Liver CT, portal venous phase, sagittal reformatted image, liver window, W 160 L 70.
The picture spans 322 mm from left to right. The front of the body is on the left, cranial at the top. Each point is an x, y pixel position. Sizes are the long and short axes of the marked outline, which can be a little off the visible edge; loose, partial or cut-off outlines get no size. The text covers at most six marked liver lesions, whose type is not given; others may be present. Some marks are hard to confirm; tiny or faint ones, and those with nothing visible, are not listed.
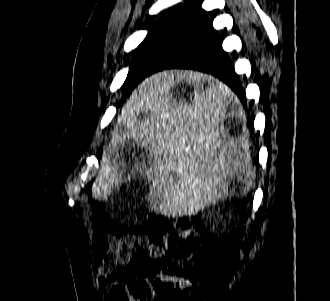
FINDINGS: This plane shows at least eight marked areas, which belong to at least six liver lesions. (1) Lobulated hypoattenuating, poorly enhancing lesion in the right liver lobe, at (131, 156). (2a) Hypoattenuating part, 42 by 20 mm, in the right liver lobe, toward the back, at (232, 125). (3) 26 by 24 mm rounded hypoattenuating lesion in the right hepatic lobe, at (183, 91). (2b) Ovoid hypoattenuating part, 28 by 18 mm, in the right hepatic lobe, posteriorly, at (237, 182). (4a) Hypoattenuating part, in the right lobe, at (158, 198). Only its margin lies in this plane. (5) Hypoattenuating focal lesion, 12 by 8 mm, in the right hepatic lobe, at (142, 116). Lesion 1's attenuation is about 40 HU; the adjacent liver is about 75 HU. It could be a cluster of lesions or two adjacent lesions that have merged.
Summary: Multiple liver lesions in the right lobe. All are hypoattenuating to the liver.